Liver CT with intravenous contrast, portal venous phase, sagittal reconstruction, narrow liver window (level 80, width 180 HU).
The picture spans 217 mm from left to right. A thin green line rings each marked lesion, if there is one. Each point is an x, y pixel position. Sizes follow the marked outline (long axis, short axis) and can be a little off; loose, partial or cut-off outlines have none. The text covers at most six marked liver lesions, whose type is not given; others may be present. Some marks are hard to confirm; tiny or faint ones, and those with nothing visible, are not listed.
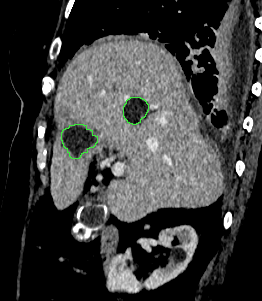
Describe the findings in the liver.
Two marked liver lesions are seen on this plane. (1) 30 by 28 mm round hypoattenuating lesion in the liver, at (77, 139). (2) 22 by 19 mm rounded hypoattenuating lesion mainly in the right lobe, at (136, 108).
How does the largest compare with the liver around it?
Lesion 1's attenuation is about 15 HU; the adjacent liver is about 85 HU. It is well circumscribed.